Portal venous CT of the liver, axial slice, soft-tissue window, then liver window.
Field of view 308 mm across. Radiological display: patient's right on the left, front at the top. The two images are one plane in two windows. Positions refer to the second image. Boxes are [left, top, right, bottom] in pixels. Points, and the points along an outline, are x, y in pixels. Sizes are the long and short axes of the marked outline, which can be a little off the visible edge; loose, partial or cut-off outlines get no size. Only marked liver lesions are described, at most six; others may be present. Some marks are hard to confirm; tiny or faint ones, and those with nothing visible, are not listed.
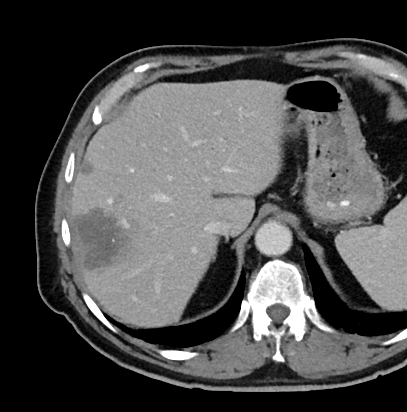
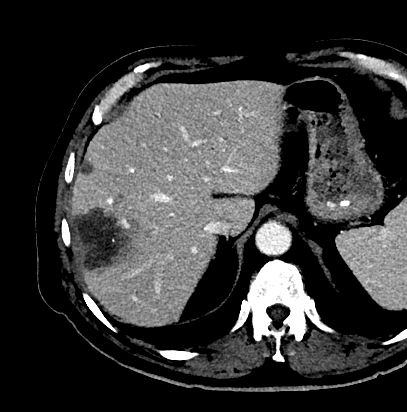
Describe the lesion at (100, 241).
Rounded hypoattenuating, poorly enhancing mass lesion in the right lobe, about 48 by 44 mm. It is hypoattenuating to the liver parenchyma by about 50 HU (35 versus 85 HU).
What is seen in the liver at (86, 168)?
Round hypoattenuating, poorly enhancing lesion in the right lobe, about 10 by 9 mm. It is hypoattenuating to the liver parenchyma by about 45 HU (45 versus 90 HU).